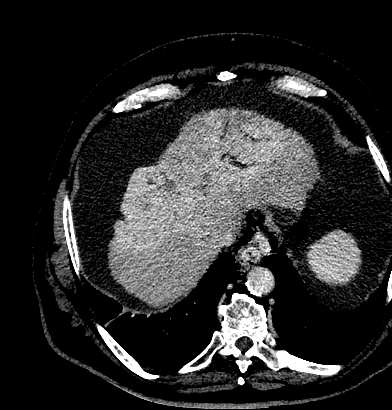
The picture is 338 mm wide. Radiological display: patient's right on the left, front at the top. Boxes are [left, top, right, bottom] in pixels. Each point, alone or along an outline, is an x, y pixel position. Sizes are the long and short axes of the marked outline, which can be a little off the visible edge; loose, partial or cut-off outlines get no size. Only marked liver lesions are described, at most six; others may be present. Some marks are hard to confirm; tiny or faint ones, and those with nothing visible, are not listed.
Liver CT with intravenous contrast, portal venous phase, transverse slice, narrow liver window (level 80, width 160 HU).
On this image: This slice shows at least two marked liver lesions. (1) Hypoattenuating lesion in the left lobe, at (233, 124). It is larger on the slices below. (2) Hypoattenuating focal lesion, 5 mm, in the left hepatic lobe, within [204, 174, 208, 179]. Lesion 2 is too small to characterize. Lesion 1's attenuation is about 75 HU; the adjacent liver is about 95 HU.
Conclusion: Multiple liver lesions in the left lobe.